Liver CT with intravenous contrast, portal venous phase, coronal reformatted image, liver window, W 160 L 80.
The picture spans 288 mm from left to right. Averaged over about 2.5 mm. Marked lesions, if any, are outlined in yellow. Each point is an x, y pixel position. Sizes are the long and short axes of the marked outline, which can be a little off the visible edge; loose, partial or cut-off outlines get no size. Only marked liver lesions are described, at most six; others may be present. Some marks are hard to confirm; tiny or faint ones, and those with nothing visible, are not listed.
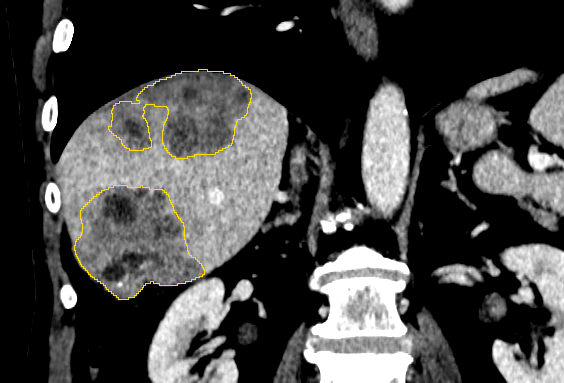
{"findings": "Two marked liver lesions are seen on this plane. (1) 70 x 58 mm hypoattenuating lesion in the right lobe, subcapsular, at (131, 236). (2) Lobulated poorly enhancing, hypoattenuating mass lesion, 74 x 43 mm overall, in the right hepatic lobe, subcapsular, at (203, 106).", "appearance": "Lesion 1 measures about 65 HU against about 105 HU in the liver around it. It is partially enhancing, ranging from about 25 to 90 HU.", "impression": "Two liver lesions in the right lobe, the largest 7.4 cm on this plane."}